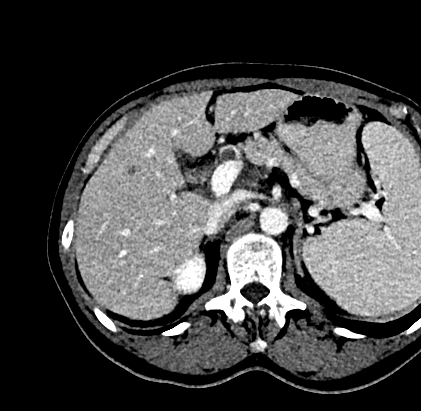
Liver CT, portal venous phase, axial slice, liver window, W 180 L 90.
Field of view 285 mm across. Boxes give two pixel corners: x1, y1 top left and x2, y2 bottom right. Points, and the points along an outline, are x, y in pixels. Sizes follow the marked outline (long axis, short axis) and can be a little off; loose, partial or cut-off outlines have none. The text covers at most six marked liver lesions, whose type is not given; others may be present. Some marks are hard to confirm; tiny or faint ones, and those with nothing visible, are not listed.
{"findings": "There is a hypoattenuating lesion in the right hepatic lobe. This slice passes near its upper end.", "position": "It lies at (132, 170).", "impression": "Hypoattenuating lesion in the right hepatic lobe on this slice."}